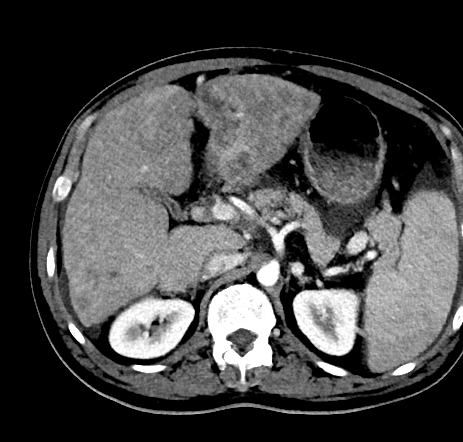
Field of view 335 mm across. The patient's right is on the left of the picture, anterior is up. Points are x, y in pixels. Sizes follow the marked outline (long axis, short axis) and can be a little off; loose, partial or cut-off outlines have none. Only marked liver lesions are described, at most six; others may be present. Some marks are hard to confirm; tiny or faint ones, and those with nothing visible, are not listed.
CT abdomen, transverse slice, narrow liver window (level 70, width 200 HU).
At least three marked liver lesions are seen on this slice. (1) Hypoattenuating lesion, in the left liver lobe, at (220, 114). (2) 20 x 16 mm faintly hypoattenuating lesion in the left hepatic lobe, at (240, 167). (3) Hypoattenuating lesion, 6 mm, in the right hepatic lobe, at (113, 274). Lesion 3 is too small to characterize. Lesion 1's attenuation is about 55 HU; the adjacent liver is about 75 HU.